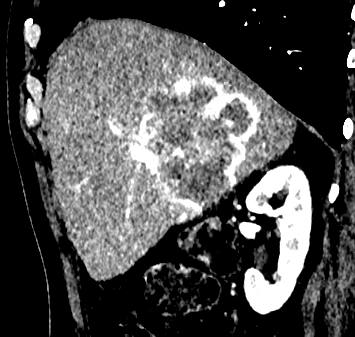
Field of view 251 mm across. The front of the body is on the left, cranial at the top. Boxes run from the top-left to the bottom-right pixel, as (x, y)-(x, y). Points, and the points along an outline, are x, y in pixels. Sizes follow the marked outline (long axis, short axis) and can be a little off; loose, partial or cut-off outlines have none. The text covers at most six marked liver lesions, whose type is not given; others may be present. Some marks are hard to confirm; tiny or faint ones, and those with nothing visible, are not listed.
CT abdomen, sagittal reformatted image, liver window.
Findings: One marked liver lesion appears as two separate parts on this plane. (1a) Large part, mostly in the right hepatic lobe, at (198, 151). (1b) Hyperattenuating part, in the liver, abutting the liver capsule, at (183, 217). Part 1a is heterogeneous, ranging from about 30 to 110 HU. It could be a cluster of lesions or two adjacent lesions that have merged.